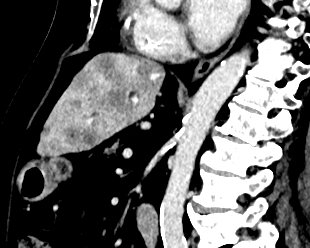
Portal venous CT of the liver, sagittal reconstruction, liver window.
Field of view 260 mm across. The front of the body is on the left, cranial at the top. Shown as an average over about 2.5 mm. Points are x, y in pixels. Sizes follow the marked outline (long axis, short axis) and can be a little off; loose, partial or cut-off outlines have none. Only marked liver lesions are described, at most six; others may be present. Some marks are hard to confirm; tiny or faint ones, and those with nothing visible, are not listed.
{"findings": "There are three marked areas on this plane; they are parts of two liver lesions. (1a) Large lobulated hypoattenuating part, in the left hepatic lobe, at (110, 104). (1b) Hypoattenuating part, 2.9 x 1.5 cm, in the left liver lobe, at (88, 137). (2) Round mildly hypoattenuating focal lesion, 1.9 x 1.8 cm, in the left lobe, at (146, 69).", "appearance": "Part 1a's attenuation is about 85 HU; the adjacent liver is about 105 HU. It may consist of adjoining lesions.", "impression": "Multiple liver lesions in the left lobe. All are hypoattenuating to the liver."}